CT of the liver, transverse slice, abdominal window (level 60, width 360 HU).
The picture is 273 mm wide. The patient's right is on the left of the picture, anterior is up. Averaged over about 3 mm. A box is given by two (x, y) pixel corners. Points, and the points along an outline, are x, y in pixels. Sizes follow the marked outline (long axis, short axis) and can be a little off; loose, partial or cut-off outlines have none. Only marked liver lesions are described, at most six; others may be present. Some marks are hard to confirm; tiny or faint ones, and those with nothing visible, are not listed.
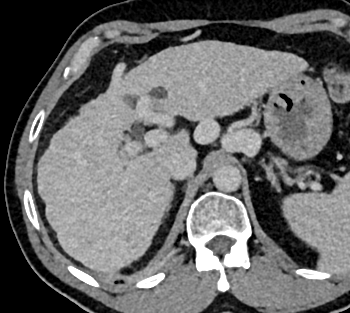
{"findings": "There is a hypoattenuating lesion in the liver, measuring about 15 by 12 mm.", "appearance": "It measures about 15 HU against about 110 HU in the liver around it. It is well circumscribed.", "position": "(149, 86)-(167, 100).", "impression": "Hypoattenuating lesion in the liver, 1.5 cm on this slice."}